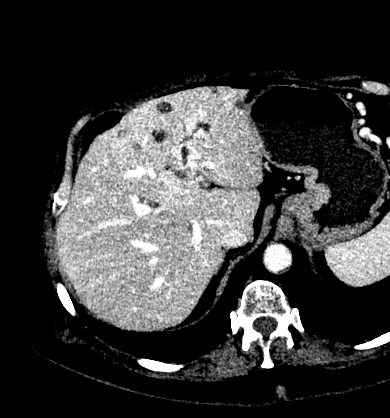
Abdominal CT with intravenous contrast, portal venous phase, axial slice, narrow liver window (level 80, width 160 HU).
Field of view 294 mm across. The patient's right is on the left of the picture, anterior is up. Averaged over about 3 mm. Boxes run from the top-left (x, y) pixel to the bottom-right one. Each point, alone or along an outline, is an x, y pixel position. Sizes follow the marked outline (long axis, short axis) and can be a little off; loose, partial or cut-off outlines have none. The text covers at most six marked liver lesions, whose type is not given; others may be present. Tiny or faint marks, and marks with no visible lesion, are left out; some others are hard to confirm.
This slice shows three marked liver lesions. (1) 12 x 10 mm hypoattenuating lesion in the liver, within (156, 101) to (171, 113). (2) Round hypoattenuating lesion, 11 x 10 mm, in the liver, within (153, 130) to (165, 141). (3) Hypoattenuating lesion, in the liver, at (206, 126). Lesion 1 measures about 40 HU against about 120 HU in the liver around it. It is well defined.